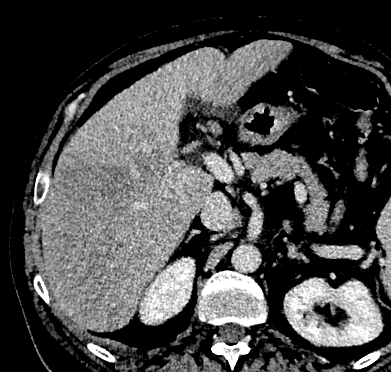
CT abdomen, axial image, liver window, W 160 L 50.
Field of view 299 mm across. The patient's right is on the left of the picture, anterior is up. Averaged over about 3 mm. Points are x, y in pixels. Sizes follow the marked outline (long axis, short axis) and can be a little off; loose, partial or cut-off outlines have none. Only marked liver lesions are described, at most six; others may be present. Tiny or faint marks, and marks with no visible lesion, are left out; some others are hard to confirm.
On this image: Faintly hypoattenuating mass in the right liver lobe. It is hypoattenuating to the liver parenchyma by about 10 HU (50 versus 60 HU). Position: (108, 181).
Summary: Faintly hypoattenuating mass in the right liver lobe on this slice.